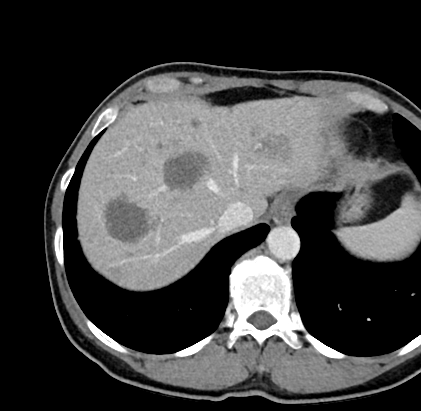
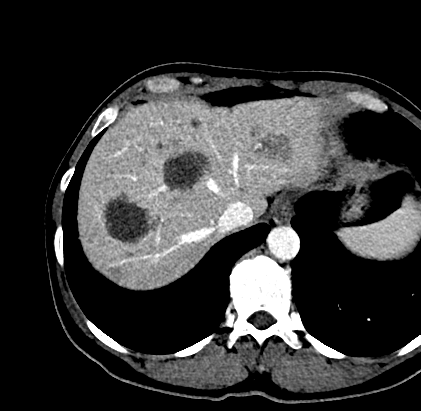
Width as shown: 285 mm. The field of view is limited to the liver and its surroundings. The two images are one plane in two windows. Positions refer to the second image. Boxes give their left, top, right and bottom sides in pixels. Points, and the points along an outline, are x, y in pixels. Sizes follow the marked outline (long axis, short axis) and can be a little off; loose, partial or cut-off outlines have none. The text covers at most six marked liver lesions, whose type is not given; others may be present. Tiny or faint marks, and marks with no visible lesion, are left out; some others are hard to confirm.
Abdominal CT with intravenous contrast, portal venous phase, axial slice, shown in an abdominal window and a narrow liver window.
{"findings": "There are five marked areas on this slice; they are parts of four liver lesions. (1) 34 by 27 mm hypoattenuating lesion in the right lobe, within left=104, top=197, right=152, bottom=242. (2a) 33 by 28 mm hypoattenuating, poorly enhancing part in the liver, within left=164, top=150, right=208, bottom=190. (3) 26 by 17 mm ovoid hypoattenuating lesion in the left lobe, within left=254, top=134, right=291, bottom=160. (4) Hypoattenuating lesion in the liver, at (195, 123). This slice passes near its upper end. (2b) Hypoattenuating part, in the liver, at (161, 147).", "appearance": "Lesion 1's attenuation is about 35 HU; the adjacent liver is about 110 HU. It is well defined.", "impression": "Multiple liver lesions in both lobes, up to 3.4 cm here. All are hypoattenuating to the liver."}